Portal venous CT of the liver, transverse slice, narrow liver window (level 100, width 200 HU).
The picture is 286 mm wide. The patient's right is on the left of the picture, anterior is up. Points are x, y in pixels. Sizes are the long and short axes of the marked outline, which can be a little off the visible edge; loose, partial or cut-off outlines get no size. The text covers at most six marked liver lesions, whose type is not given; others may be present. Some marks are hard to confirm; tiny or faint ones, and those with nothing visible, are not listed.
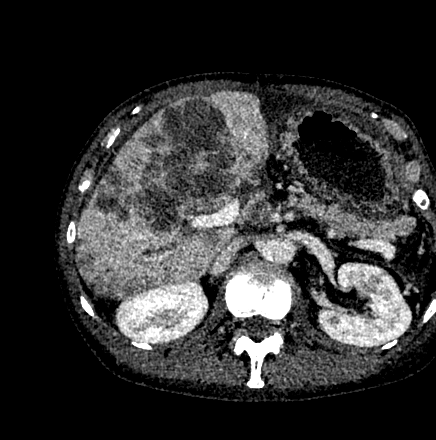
Findings: This slice shows at least four marked areas, which belong to at least two liver lesions. (1a) Lobulated hypoattenuating part, 107 by 75 mm overall, in the liver, at (193, 154). (2) Hypoattenuating lesion, in the right lobe, at (85, 262). It is larger on the slices above. (1b) Hypoattenuating part in the right hepatic lobe, posteriorly, at (129, 291). (1c) 10 by 8 mm oval hypoattenuating part in the liver, at (212, 236). Part 1a measures about 55 HU against about 115 HU in the liver around it. It is partially enhancing, ranging from about 30 to 100 HU. It could be a cluster of lesions or two adjacent lesions that have merged.
Impression: Multiple liver lesions in both lobes, up to 10.7 cm here. All are hypoattenuating to the liver.